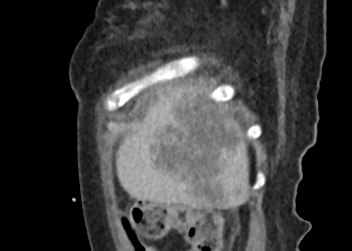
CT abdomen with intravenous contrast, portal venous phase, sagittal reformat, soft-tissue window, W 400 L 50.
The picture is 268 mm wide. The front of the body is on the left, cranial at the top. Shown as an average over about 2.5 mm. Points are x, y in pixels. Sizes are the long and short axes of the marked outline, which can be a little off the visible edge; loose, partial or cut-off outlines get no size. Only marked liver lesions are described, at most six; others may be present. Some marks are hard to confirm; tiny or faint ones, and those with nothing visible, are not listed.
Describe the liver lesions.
A lobulated poorly enhancing, hypoattenuating mass is seen in the right hepatic lobe; it measures about 90 by 70 mm overall on this plane.
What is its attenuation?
It is hypoattenuating to the liver parenchyma by about 60 HU (50 versus 110 HU). It could be a cluster of lesions or two adjacent lesions that have merged.